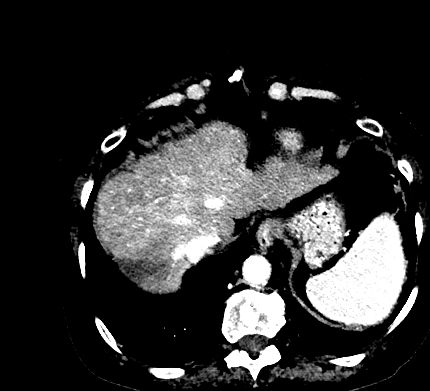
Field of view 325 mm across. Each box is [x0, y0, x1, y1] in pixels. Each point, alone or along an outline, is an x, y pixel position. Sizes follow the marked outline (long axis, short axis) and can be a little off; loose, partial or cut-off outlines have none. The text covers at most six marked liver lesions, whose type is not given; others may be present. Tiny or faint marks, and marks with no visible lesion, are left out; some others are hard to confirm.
CT of the liver, transverse slice, liver window, W 150 L 60.
This slice shows a hypoattenuating lesion in the right lobe. It measures about 20 HU against about 60 HU in the liver around it. It lies at (135, 268).